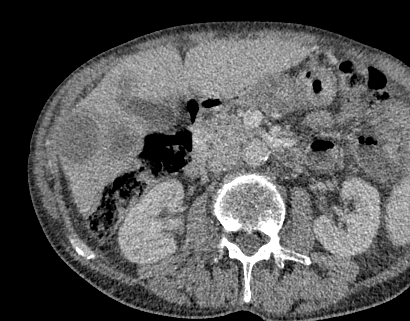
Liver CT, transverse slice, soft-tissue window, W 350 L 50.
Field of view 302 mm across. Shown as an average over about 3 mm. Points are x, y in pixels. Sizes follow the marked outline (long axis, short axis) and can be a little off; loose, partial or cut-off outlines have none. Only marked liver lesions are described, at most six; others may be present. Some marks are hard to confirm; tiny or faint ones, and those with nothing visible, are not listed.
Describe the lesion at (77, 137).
Large hypoattenuating lesion in the right liver lobe. It is larger on the slices above. It measures about 40 HU against about 75 HU in the liver around it.
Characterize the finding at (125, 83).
Oval hypoattenuating lesion in the right hepatic lobe, anteriorly, about 16 by 11 mm. Its attenuation is about 50 HU; the adjacent liver is about 80 HU.